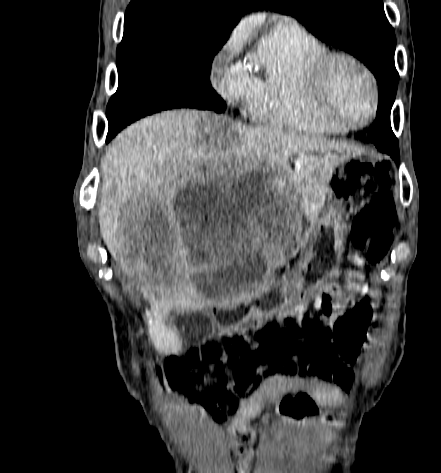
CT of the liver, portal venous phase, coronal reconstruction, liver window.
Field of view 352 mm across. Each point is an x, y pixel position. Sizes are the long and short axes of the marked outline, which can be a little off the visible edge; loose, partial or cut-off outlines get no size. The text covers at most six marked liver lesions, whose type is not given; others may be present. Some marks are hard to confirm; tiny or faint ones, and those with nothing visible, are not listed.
- Findings: There is a large lobulated poorly enhancing, hypoattenuating lesion in the liver.
- Appearance: It measures about 55 HU against about 90 HU in the liver around it. It may consist of adjoining lesions.
- Position: (211, 234).
- Impression: Large lobulated poorly enhancing, hypoattenuating lesion in the liver on this plane.